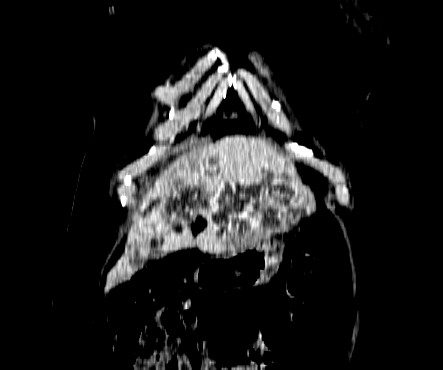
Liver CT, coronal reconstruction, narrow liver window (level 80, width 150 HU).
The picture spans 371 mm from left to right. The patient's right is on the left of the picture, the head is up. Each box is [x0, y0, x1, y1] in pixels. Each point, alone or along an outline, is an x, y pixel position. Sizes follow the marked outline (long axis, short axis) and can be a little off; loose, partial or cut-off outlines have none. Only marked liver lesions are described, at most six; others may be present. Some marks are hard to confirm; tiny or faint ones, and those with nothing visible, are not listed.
Description: There are three marked areas on this plane; they are parts of two liver lesions. (1a) Hypoattenuating part, 119 x 63 mm overall, in the left liver lobe, outline 263,170 289,176 301,217 292,226 284,223 261,244 246,250 227,250 218,235 217,224 210,217 197,217 182,232 174,232 161,214 161,200 170,179 182,179 190,185 202,182 215,203 226,182 250,185 262,178. (1b) Hypoattenuating part in the liver, at (140, 253). (2) Hypoattenuating focal lesion, 16 x 14 mm, in the left lobe, outline 208,158 215,158 215,160 217,161 218,172 215,172 214,175 205,175 204,164 205,161 208,160. Part 1a measures about 70 HU against about 115 HU in the liver around it. It is heterogeneous, ranging from about 30 to 115 HU. It may consist of adjoining lesions.
Summary: Multiple liver lesions, up to 11.9 cm here. All are hypoattenuating to the liver.